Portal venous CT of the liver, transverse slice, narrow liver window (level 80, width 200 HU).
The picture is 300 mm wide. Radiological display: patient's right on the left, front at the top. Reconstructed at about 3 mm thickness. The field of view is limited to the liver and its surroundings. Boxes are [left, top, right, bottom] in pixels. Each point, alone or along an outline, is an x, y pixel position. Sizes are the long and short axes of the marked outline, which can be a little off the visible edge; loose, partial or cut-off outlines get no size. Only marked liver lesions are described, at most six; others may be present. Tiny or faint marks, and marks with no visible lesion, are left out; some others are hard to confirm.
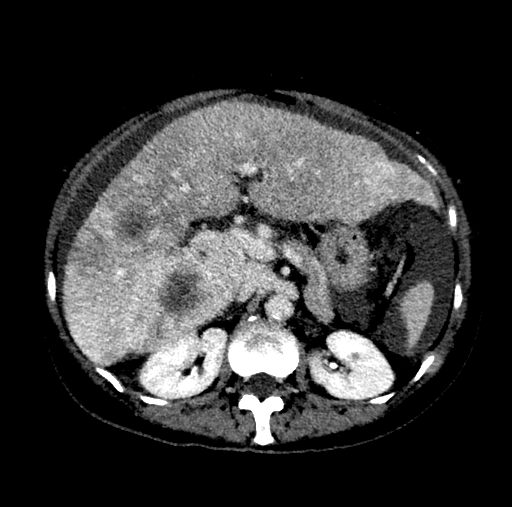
FINDINGS: Three focal liver lesions are marked on this slice. (1) Lobulated hypoattenuating mass, mainly in the right lobe, at (183, 293). (2) 22 x 20 mm poorly enhancing, hypoattenuating lesion in the right liver lobe, within [116, 206, 153, 239]. (3) Hypoattenuating lesion in the liver, at (202, 253). Lesion 1's attenuation is about 60 HU; the adjacent liver is about 115 HU. It enhances only in part, measuring from about 30 to 105 HU. It could be a cluster of lesions or two adjacent lesions that have merged.
Summary: Multiple liver lesions. All are hypoattenuating to the liver.